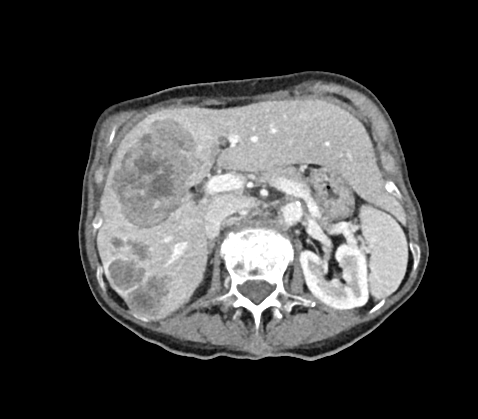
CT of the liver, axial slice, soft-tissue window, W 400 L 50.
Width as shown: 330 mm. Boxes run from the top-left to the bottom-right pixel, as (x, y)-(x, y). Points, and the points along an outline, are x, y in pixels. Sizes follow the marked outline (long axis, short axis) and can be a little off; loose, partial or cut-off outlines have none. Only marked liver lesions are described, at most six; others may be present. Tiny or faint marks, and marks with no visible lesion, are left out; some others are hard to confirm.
This slice shows four marked areas, which belong to two liver lesions. (1) 77 by 52 mm hypoattenuating lesion mainly in the right lobe, outline (158, 120) (174, 121) (189, 133) (195, 143) (194, 156) (199, 163) (189, 178) (185, 196) (180, 205) (169, 217) (161, 223) (149, 227) (139, 227) (126, 218) (120, 199) (113, 188) (112, 180) (115, 171) (121, 165) (125, 152) (143, 135) (149, 133) (153, 122). (2a) 49 by 29 mm hypoattenuating part in the right lobe, toward the back, outline (117, 257) (134, 259) (143, 269) (144, 276) (146, 278) (156, 277) (163, 278) (165, 280) (166, 294) (162, 301) (161, 310) (157, 314) (149, 314) (132, 305) (127, 297) (127, 294) (117, 289) (111, 283) (108, 275) (108, 266). (2b) Oval hypoattenuating part, 14 by 10 mm, in the right lobe, outline (131, 243) (137, 243) (144, 246) (146, 248) (146, 257) (143, 259) (137, 258) (132, 252). (2c) 8 mm hypoattenuating part in the right hepatic lobe, outline (114, 239) (121, 240) (123, 245) (120, 248) (116, 248) (112, 243). Lesion 1's attenuation is about 90 HU; the adjacent liver is about 145 HU. Its attenuation is heterogeneous, from about 35 to 120 HU. It is well circumscribed.